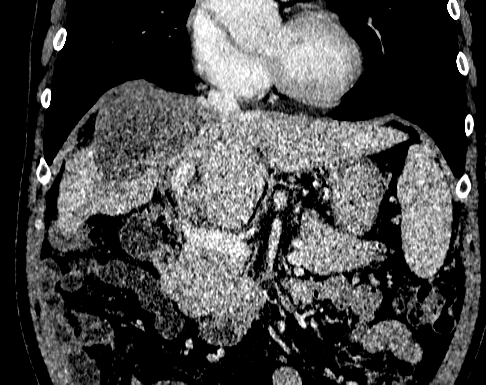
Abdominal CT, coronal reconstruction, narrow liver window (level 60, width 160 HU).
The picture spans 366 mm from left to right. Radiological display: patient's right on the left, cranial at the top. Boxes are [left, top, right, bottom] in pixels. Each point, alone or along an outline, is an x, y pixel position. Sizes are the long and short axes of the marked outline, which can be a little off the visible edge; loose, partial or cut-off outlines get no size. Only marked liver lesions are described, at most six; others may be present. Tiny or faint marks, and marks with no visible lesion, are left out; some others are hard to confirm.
Findings: Large hypoattenuating lesion mainly in the right lobe, abutting the liver capsule. Its attenuation is about 40 HU; the adjacent liver is about 70 HU. Position: (154, 126).
Conclusion: Large hypoattenuating lesion mainly in the right lobe.